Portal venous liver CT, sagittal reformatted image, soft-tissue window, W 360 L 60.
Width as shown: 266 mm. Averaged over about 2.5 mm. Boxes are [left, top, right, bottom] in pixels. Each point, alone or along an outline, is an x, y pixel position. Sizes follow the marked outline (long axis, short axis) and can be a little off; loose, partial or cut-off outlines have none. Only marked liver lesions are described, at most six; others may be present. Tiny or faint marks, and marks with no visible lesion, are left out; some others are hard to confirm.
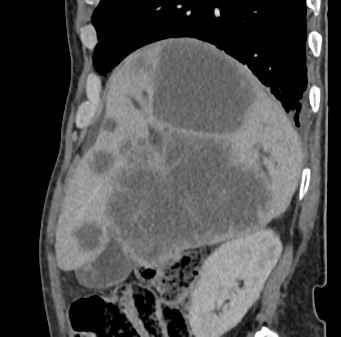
This plane shows four marked areas, which belong to three liver lesions. (1a) Large lobulated hypoattenuating part in the right hepatic lobe, at (190, 190). (2) 23 by 23 mm rounded hypoattenuating lesion in the liver, within [74, 223, 101, 250]. (1b) 20 by 17 mm hypoattenuating, poorly enhancing part in the liver, within [90, 151, 113, 173]. (3) 12 by 11 mm round hypoattenuating lesion in the liver, within [103, 118, 116, 131]. Part 1a is hypoattenuating to the liver parenchyma by about 55 HU (30 versus 85 HU). It could be a cluster of lesions or two adjacent lesions that have merged.